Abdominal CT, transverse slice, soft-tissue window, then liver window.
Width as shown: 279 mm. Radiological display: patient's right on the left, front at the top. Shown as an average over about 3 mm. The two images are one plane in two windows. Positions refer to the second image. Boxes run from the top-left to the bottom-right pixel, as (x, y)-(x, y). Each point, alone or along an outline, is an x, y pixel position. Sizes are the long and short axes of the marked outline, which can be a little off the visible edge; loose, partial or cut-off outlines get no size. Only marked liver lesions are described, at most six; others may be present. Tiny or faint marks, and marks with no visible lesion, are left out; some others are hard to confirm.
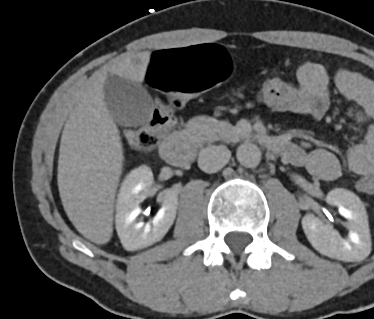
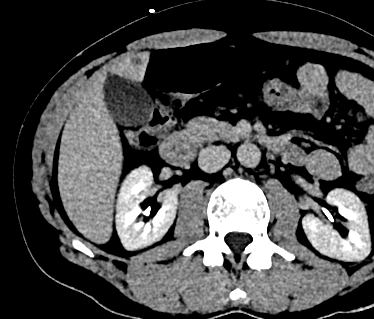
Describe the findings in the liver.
Hypoattenuating lesion in the liver, about 7 mm.
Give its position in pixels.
Location on the image: (132, 57)-(140, 64).